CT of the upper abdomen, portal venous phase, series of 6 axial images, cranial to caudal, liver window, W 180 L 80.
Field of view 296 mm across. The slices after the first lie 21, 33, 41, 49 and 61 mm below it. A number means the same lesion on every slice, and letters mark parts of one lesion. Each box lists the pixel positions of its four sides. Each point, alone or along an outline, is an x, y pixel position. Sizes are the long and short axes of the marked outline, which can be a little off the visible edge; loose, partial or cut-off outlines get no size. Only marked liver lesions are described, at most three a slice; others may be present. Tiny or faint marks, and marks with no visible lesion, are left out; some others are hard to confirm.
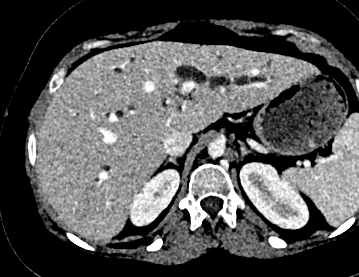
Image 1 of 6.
No focal liver lesion is marked on this slice.
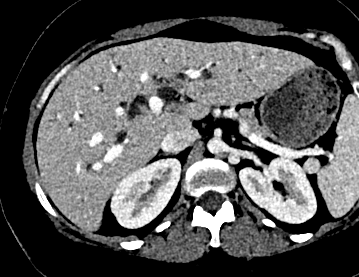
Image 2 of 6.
(1) There is a poorly enhancing, hypoattenuating lesion in the liver. This slice passes near its upper end. It is hypoattenuating to the liver parenchyma by about 35 HU (60 versus 95 HU). It lies at (165, 84).
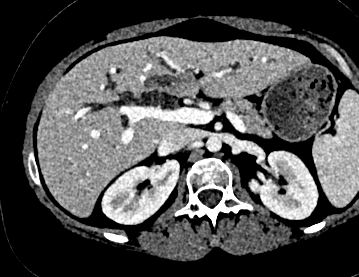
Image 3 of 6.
(1) Hypoattenuating mass in the liver. Its attenuation is about 65 HU; the adjacent liver is about 95 HU. It is partially enhancing, ranging from about 20 to 90 HU. Position: (166, 85).
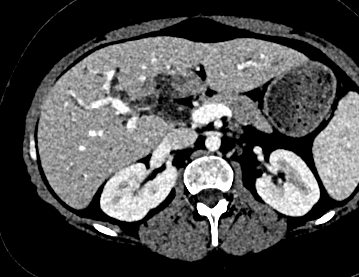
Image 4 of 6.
(1) A hypoattenuating lesion is seen in the liver, abutting the liver capsule. Its attenuation is about 55 HU; the adjacent liver is about 90 HU. It enhances only in part, measuring from about 15 to 85 HU. It lies at (164, 86).
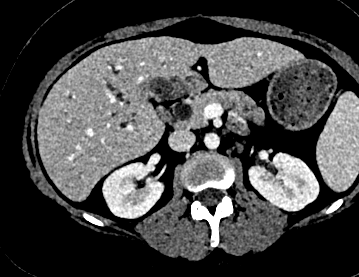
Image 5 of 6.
(1) A hypoattenuating mass is seen in the liver; it measures about 47 by 19 mm on this slice. It measures about 50 HU against about 95 HU in the liver around it. It enhances only in part, measuring from about 20 to 80 HU. Location on the image: left=143, top=76, right=198, bottom=99.
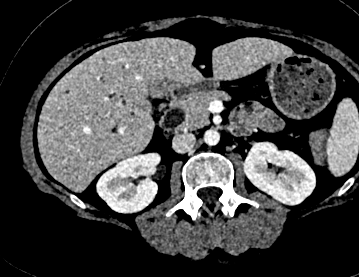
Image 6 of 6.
(1) This slice shows a hypoattenuating focal lesion in the liver. It is larger on the slices above. Its attenuation is about 70 HU; the adjacent liver is about 95 HU. It lies at (164, 86).
Conclusion: One liver lesion is marked in the scan.